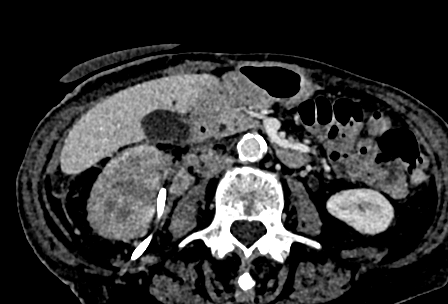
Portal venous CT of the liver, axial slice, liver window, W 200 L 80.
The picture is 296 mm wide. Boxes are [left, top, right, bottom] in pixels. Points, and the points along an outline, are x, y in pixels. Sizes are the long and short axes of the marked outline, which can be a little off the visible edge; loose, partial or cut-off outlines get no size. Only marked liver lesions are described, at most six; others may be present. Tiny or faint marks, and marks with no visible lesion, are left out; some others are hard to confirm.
- Findings: This slice shows a hypoattenuating lesion in the liver, about 4 mm. At this size it is too small to characterize.
- Position: Its bounding box is [172, 100, 176, 105].
- Impression: Hypoattenuating lesion in the liver, 4 mm on this slice.